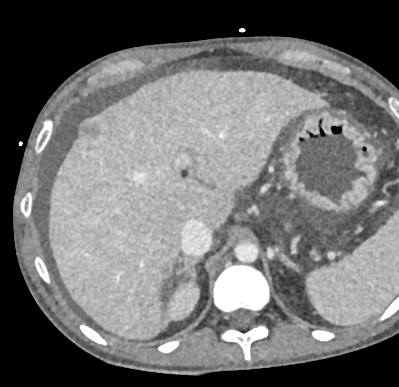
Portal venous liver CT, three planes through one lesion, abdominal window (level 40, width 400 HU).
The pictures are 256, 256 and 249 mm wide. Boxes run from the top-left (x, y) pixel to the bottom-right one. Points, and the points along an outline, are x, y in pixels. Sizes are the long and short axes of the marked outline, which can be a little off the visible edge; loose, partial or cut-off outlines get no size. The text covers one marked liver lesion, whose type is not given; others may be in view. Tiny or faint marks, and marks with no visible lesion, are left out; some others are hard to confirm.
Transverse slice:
There is a round hypoattenuating lesion in the right liver lobe, toward the front, measuring about 12 x 10 mm. It is hypoattenuating to the liver parenchyma by about 40 HU (80 versus 120 HU). Location on the image: (82, 122) to (99, 137).
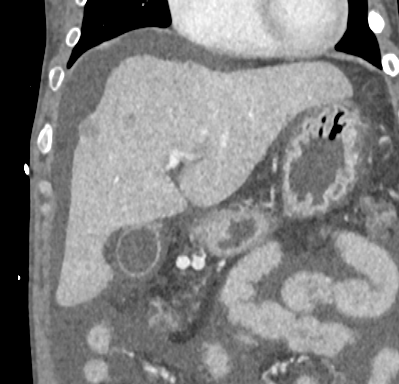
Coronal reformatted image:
12 x 12 mm. Location on the image: (82, 121) to (99, 138).
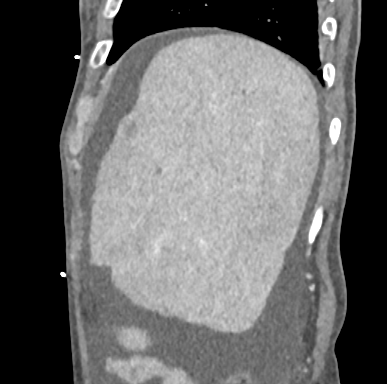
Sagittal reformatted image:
12 x 11 mm. Position: (122, 121) to (137, 138).
IMPRESSION: The lesion is 1.2 x 1.0 x 1.1 cm in extent (transverse x anteroposterior x craniocaudal), about 0.7 mL.